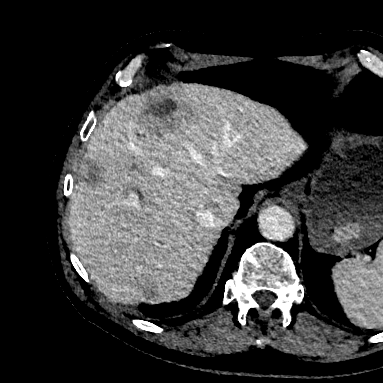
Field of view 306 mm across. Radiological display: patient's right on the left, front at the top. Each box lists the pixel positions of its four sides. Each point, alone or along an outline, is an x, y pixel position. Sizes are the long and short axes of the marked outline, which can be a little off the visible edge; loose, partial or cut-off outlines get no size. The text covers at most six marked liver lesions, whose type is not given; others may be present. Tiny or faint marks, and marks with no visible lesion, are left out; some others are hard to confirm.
CT of the upper abdomen with intravenous contrast, portal venous phase, transverse slice, narrow liver window (level 80, width 160 HU).
FINDINGS: This slice shows two marked liver lesions. (1) Rounded hypoattenuating lesion, 33 by 28 mm, in the liver, outline (165, 98) (173, 100) (182, 109) (181, 120) (177, 127) (173, 130) (166, 130) (156, 133) (148, 128) (142, 116) (142, 110) (144, 104) (147, 101) (160, 100). (2) 23 by 19 mm hypoattenuating focal lesion in the right liver lobe, outline (88, 160) (96, 162) (104, 169) (103, 181) (94, 188) (87, 187) (81, 179) (85, 170) (85, 164). Lesion 1 measures about 70 HU against about 95 HU in the liver around it.
IMPRESSION: Multiple liver lesions, up to 3.3 cm here.